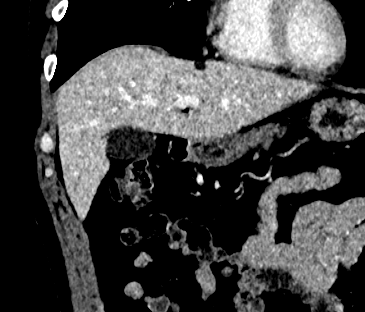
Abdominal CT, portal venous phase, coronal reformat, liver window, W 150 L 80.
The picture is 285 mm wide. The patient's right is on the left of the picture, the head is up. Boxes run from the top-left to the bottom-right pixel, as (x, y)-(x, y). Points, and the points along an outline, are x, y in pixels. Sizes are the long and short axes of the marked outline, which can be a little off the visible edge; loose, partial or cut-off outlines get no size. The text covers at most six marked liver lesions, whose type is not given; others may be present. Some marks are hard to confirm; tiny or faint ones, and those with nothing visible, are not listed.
On this image: A rounded hypoattenuating focal lesion is seen in the liver, abutting the liver capsule; it measures about 10 by 10 mm on this plane. Its attenuation is about 10 HU; the adjacent liver is about 105 HU. Its margin is well defined. Location on the image: (195, 58)-(205, 69).
Impression: Rounded hypoattenuating focal lesion in the liver, 1.0 cm on this plane.